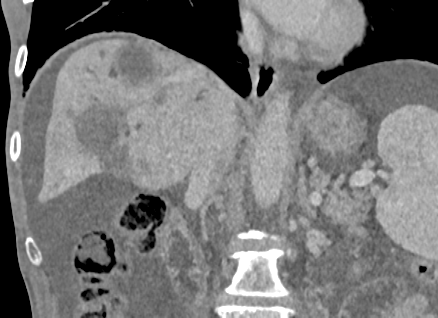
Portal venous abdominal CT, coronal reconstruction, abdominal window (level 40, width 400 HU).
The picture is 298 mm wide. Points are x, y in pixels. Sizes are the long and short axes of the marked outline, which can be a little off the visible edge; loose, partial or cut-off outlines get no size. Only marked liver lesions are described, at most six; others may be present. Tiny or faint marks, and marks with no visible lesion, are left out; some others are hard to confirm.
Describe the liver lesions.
This plane shows four marked areas, which belong to two liver lesions. (1) Large lobulated hypoattenuating lesion in the right hepatic lobe, at (102, 130). (2a) Hypoattenuating part, in the right liver lobe, at (133, 64). (2b) 0.9 x 0.7 cm hypoattenuating part in the right hepatic lobe, at (159, 97). (2c) Hypoattenuating part, 0.5 cm, in the right lobe, at (102, 52).
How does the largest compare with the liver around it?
Lesion 1's attenuation is about 45 HU; the adjacent liver is about 95 HU. It is partially enhancing, ranging from about 20 to 75 HU. Its outline is notched, as when neighboring lesions touch.